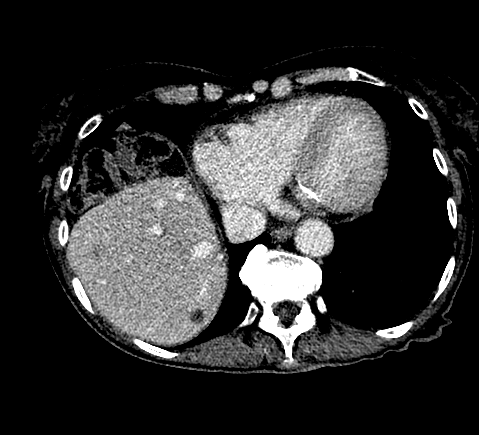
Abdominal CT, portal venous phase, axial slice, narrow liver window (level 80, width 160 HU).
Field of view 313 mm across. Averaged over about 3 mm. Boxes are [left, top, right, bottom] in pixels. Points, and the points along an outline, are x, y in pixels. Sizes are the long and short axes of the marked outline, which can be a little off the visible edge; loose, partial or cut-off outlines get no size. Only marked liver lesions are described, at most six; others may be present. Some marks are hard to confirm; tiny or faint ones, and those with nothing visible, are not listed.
FINDINGS: This slice shows a round hypoattenuating lesion in the right hepatic lobe, posteriorly, about 10 by 9 mm. It is hypoattenuating to the liver parenchyma by about 60 HU (35 versus 95 HU). It is well defined. Its bounding box is [190, 309, 204, 322].
Impression: Round hypoattenuating lesion in the right hepatic lobe, 1.0 cm on this slice.